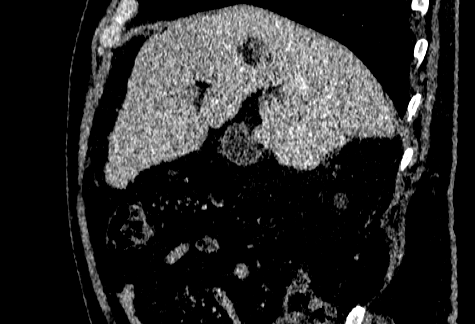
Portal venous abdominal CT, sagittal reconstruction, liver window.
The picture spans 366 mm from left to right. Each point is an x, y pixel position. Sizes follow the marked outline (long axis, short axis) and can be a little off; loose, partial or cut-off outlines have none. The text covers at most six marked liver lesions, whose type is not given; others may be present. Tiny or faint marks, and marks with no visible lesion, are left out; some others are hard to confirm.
- Findings: This plane shows a hypoattenuating focal lesion in the right lobe, about 27 x 23 mm.
- Appearance: It is hypoattenuating to the liver parenchyma by about 65 HU (15 versus 80 HU). Its attenuation is heterogeneous, from about -30 to 60 HU. Its margin is well defined.
- Impression: Hypoattenuating focal lesion, 2.7 cm, in the right lobe.